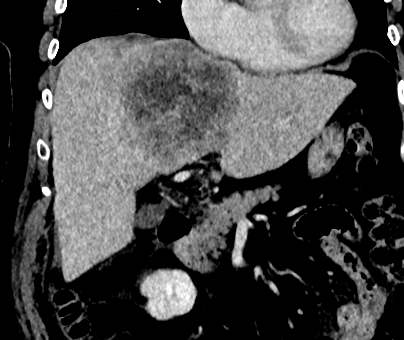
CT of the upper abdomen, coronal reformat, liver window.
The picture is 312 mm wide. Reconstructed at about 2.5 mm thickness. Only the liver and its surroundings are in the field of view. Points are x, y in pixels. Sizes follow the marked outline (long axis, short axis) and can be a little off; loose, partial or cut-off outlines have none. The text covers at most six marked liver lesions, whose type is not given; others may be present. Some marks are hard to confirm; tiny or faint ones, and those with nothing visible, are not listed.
On this image: A hypoattenuating lesion is seen in the liver; it measures about 99 x 92 mm on this plane. It is hypoattenuating to the liver parenchyma by about 35 HU (50 versus 85 HU). It is heterogeneous, ranging from about 20 to 75 HU.
Summary: Hypoattenuating lesion in the liver, 9.9 cm on this plane.